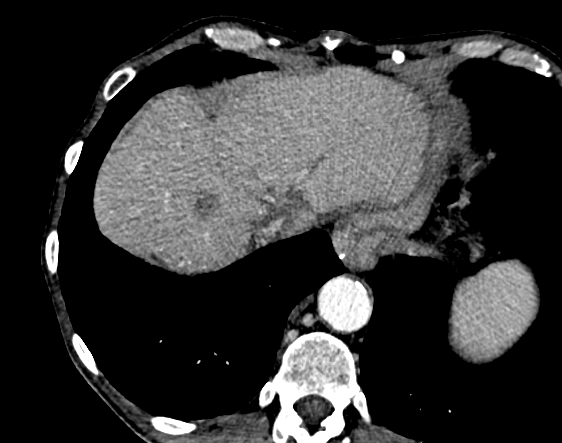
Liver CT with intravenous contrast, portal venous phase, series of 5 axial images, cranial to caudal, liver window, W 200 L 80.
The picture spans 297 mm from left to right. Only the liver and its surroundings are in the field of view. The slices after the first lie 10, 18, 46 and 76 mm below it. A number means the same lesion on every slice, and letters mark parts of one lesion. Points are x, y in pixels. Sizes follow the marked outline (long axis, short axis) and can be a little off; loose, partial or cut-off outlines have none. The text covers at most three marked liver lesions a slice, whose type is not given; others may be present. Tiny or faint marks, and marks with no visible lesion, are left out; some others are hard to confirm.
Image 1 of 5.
(1) There is a rounded hypoattenuating lesion in the liver, measuring about 1.7 x 1.5 cm. Its attenuation is about 60 HU; the adjacent liver is about 90 HU.
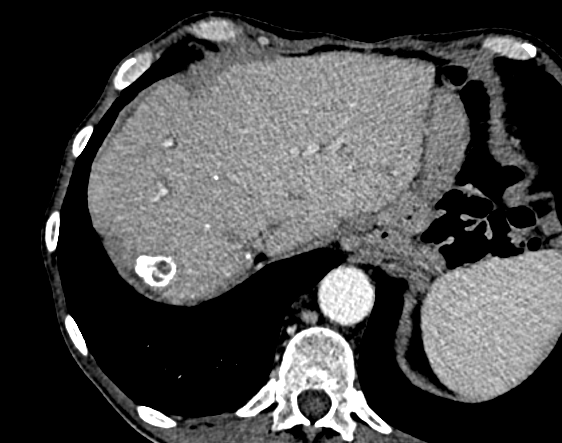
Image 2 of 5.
(2) This slice shows a hyperattenuating lesion in the right liver lobe, about 2.1 x 1.7 cm. Its attenuation is about 175 HU; the adjacent liver is about 85 HU. A markedly hyperattenuating focus of over 500 HU lies within it.
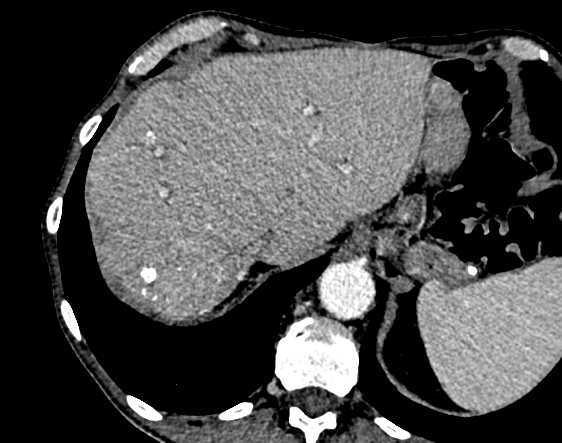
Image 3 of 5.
(2) This slice shows a hyperattenuating focal lesion in the right lobe. It contains markedly hyperattenuating material (over 500 HU). Position: (148, 272).
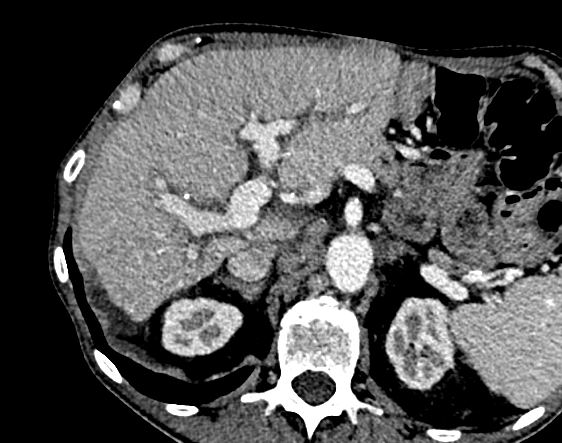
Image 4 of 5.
No liver lesion is outlined on this slice. The liver measures about 95 HU.
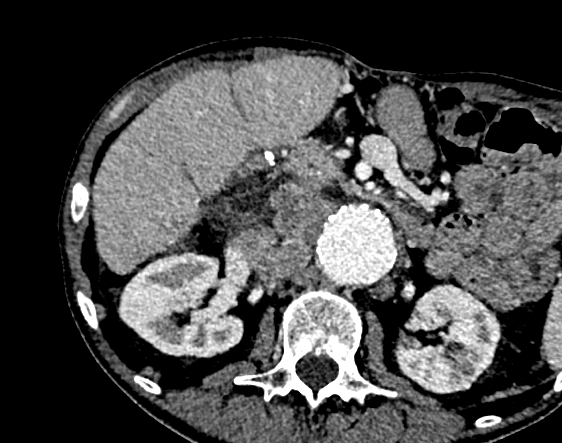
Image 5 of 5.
No focal liver lesion is marked on this slice. Liver attenuation is about 100 HU.
Impression: The scan holds two marked liver lesions.